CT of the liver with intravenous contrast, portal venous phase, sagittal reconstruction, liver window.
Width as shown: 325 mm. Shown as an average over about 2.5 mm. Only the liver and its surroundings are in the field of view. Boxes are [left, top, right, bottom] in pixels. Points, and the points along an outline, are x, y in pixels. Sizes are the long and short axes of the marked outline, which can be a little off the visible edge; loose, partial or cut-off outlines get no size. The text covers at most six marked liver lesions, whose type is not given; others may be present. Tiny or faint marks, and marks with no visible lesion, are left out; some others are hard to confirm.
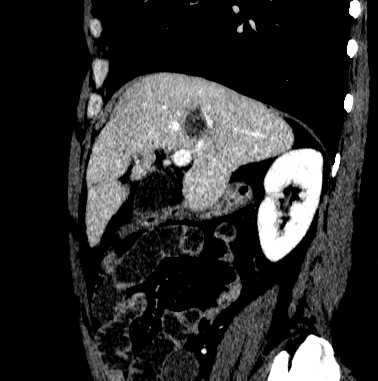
{"findings": "A hypoattenuating, poorly enhancing lesion is seen mainly in the right lobe; it measures about 25 by 19 mm on this plane.", "appearance": "Its attenuation is about 50 HU; the adjacent liver is about 110 HU.", "position": "Its bounding box is [184, 109, 205, 136].", "impression": "Hypoattenuating, poorly enhancing lesion mainly in the right lobe, up to 2.5 cm here."}